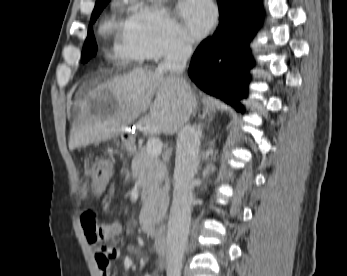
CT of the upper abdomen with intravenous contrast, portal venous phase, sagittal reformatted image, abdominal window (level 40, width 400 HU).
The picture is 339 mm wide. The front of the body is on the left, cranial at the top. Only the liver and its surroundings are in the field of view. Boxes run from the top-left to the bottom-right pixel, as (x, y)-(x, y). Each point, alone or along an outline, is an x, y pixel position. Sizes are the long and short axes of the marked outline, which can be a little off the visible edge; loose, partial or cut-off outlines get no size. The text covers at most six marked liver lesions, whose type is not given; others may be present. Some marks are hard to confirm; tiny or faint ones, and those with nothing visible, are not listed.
{"findings": "Hypoattenuating lesion in the left liver lobe, about 33 by 31 mm.", "appearance": "It is hypoattenuating to the liver parenchyma by about 45 HU (25 versus 70 HU).", "position": "Its edge follows (99, 88) (110, 88) (116, 94) (116, 97) (119, 104) (116, 114) (114, 116) (109, 116) (108, 118) (105, 118) (104, 120) (99, 120) (98, 118) (94, 118) (93, 116) (91, 116) (89, 112) (88, 98) (92, 95) (93, 92) (95, 92).", "impression": "Hypoattenuating lesion, 3.3 cm, in the left liver lobe."}